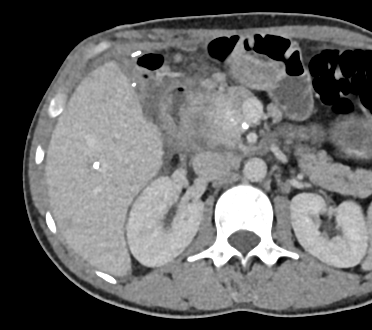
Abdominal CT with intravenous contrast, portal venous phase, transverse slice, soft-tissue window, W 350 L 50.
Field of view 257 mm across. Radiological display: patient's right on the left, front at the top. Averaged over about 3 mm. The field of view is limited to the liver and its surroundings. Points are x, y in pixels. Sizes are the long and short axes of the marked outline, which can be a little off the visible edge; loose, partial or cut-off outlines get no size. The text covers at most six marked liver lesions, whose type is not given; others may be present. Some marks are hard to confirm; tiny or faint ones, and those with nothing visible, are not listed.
- Findings: Hypoattenuating lesion in the right lobe, posteriorly.
- Position: (68, 222).
- Impression: Hypoattenuating lesion in the right lobe.